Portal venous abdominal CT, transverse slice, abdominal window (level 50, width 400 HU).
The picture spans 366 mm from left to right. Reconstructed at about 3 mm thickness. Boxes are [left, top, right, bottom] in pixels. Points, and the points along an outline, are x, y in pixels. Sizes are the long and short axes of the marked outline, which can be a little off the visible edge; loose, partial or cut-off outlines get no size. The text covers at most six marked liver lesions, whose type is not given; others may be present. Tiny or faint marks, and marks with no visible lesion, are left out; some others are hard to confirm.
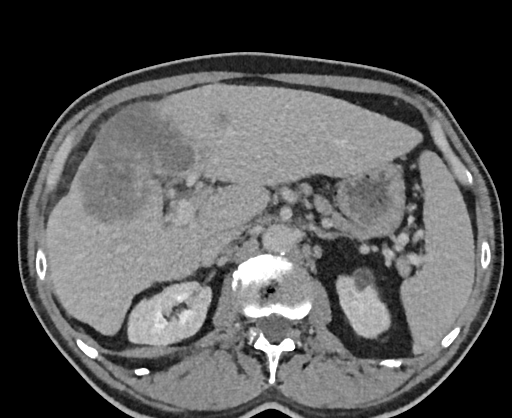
Two marked liver lesions are seen on this slice. (1) 93 x 70 mm hypoattenuating, poorly enhancing lesion mostly in the right hepatic lobe, subcapsular, outline 136,101 151,102 161,110 164,117 170,120 191,145 194,162 189,169 181,172 148,170 146,173 152,192 138,214 131,219 104,222 84,208 78,177 92,157 102,127. (2) Round poorly enhancing, hypoattenuating focal lesion, 11 x 10 mm, in the left hepatic lobe, outline 219,113 225,113 228,115 229,122 225,126 220,126 216,122 216,118. Lesion 1 is hypoattenuating to the liver parenchyma by about 45 HU (45 versus 90 HU).